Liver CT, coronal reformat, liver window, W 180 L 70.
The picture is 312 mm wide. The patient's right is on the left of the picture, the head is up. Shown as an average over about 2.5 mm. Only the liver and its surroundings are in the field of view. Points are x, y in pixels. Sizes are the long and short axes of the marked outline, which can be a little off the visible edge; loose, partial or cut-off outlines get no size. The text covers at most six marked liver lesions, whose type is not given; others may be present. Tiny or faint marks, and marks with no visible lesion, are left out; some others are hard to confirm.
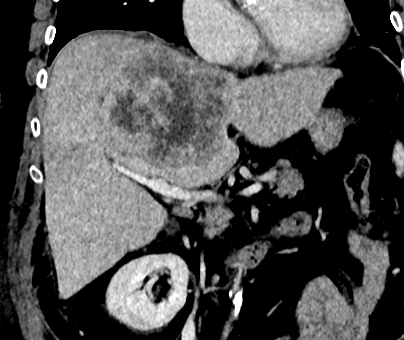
{"findings": "Large hypoattenuating mass lesion in the liver.", "appearance": "Its attenuation is about 55 HU; the adjacent liver is about 90 HU. Its attenuation is heterogeneous, from about 25 to 85 HU.", "position": "(180, 122).", "impression": "Large hypoattenuating mass lesion in the liver on this plane."}